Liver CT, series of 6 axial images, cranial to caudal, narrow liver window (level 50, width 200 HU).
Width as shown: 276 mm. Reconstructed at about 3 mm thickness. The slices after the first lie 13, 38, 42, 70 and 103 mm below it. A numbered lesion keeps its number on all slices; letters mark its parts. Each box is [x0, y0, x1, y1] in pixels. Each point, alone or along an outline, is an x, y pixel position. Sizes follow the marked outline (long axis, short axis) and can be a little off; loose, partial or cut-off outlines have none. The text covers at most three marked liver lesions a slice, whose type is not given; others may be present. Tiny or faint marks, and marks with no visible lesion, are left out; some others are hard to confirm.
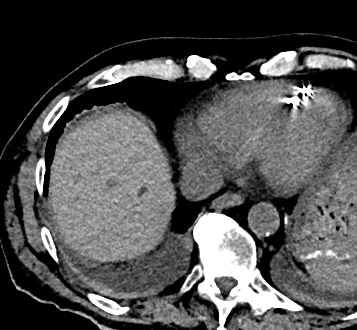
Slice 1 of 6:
(1) Hypoattenuating focal lesion in the right liver lobe, about 8 by 5 mm. At this size it is too small to characterize. Its bounding box is [138, 187, 146, 195].
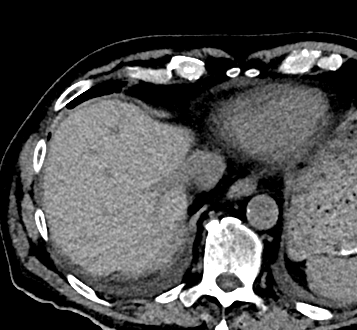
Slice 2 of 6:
No marked lesion here. The liver measures about 65 HU.
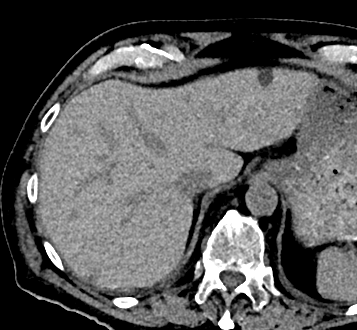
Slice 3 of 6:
(2) A rounded hypoattenuating lesion is seen in the left liver lobe, subcapsular; it measures about 13 by 12 mm on this slice. It is hypoattenuating to the liver parenchyma by about 60 HU (5 versus 65 HU). Its margin is well defined. Position: [258, 70, 272, 86].
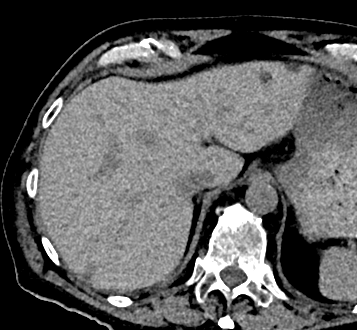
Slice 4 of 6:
This slice shows two marked liver lesions. (2) 10 by 9 mm round hypoattenuating lesion in the left liver lobe, within [260, 72, 271, 83]. (3) Ovoid hypoattenuating lesion, 10 by 7 mm, in the left lobe, subcapsular, within [287, 63, 298, 71]. Lesion 2 is hypoattenuating to the liver parenchyma by about 45 HU (20 versus 65 HU).
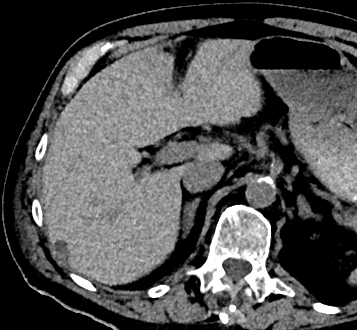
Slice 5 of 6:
(4) A hypoattenuating lesion is seen in the right liver lobe, posteriorly. It measures about 15 HU against about 60 HU in the liver around it. Position: (60, 247).
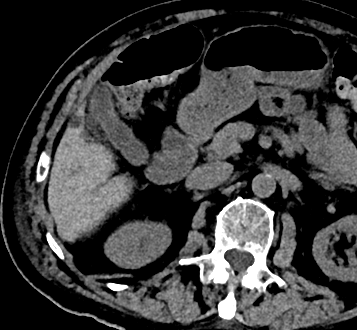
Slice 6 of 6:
(5) Rounded hypoattenuating focal lesion in the right lobe, subcapsular, about 10 by 9 mm. It measures about 10 HU against about 50 HU in the liver around it. It lies within [70, 116, 81, 127].
Summary: These slices show five marked liver lesions in both lobes. The largest has a longest axial diameter of 13 mm over all slices, spans 11 mm from top to bottom and holds about 0.89 mL.